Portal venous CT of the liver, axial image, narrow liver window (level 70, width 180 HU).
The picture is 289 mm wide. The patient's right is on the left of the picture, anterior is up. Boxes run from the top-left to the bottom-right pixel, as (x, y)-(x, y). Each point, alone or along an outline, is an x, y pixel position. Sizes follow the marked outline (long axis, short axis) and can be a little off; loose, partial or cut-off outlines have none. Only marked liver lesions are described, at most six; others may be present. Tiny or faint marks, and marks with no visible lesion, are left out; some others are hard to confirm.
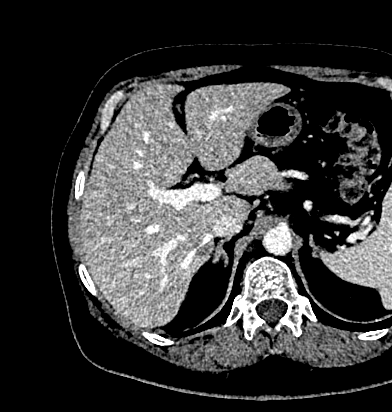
There is a hypoattenuating lesion in the right liver lobe, measuring about 12 x 10 mm. It is hypoattenuating to the liver parenchyma by about 25 HU (65 versus 90 HU). It lies within (195, 245)-(209, 257).